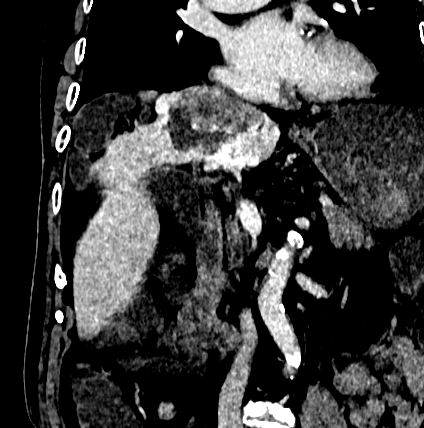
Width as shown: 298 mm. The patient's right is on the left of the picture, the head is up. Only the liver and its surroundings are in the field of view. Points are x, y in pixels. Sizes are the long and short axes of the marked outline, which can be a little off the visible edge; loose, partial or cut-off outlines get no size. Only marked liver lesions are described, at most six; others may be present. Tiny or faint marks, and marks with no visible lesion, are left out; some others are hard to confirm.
CT of the liver, portal venous phase, coronal reconstruction, narrow liver window (level 80, width 150 HU).
On this image: This plane shows a large lesion with heterogeneous contrast enhancement in the liver, subcapsular. It enhances only in part, measuring from about 25 to 160 HU. Position: (210, 120).
Conclusion: Large lesion with heterogeneous contrast enhancement in the liver.